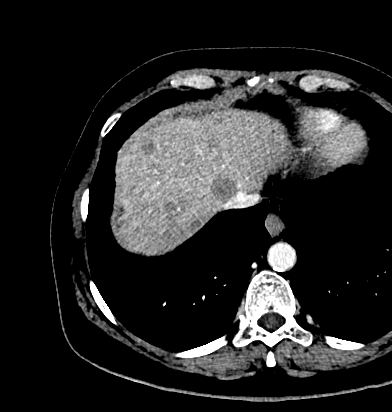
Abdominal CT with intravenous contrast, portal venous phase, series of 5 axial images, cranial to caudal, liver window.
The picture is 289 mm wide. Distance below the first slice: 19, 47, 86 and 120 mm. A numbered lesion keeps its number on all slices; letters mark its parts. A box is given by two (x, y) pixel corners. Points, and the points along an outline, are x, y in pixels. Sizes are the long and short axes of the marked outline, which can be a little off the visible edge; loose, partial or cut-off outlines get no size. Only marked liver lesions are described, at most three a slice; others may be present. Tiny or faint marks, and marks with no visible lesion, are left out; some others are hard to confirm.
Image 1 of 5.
At least two marked liver lesions are seen on this slice. (1) Round hypoattenuating lesion, 20 by 18 mm, in the liver, within (211, 176)-(236, 201). (2) 10 by 10 mm round hypoattenuating lesion in the right liver lobe, anteriorly, within (142, 141)-(154, 153). Lesion 1 is hypoattenuating to the liver parenchyma by about 30 HU (70 versus 100 HU).
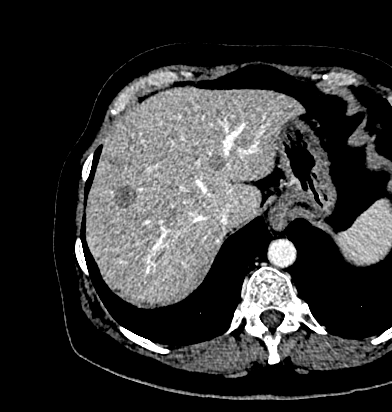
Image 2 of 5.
This slice shows three marked liver lesions. (3) Hypoattenuating, poorly enhancing focal lesion, 17 by 16 mm, in the right hepatic lobe, within (114, 186)-(136, 207). (4) 11 by 11 mm rounded hypoattenuating lesion in the liver, within (210, 156)-(224, 169). (5) Hypoattenuating lesion in the right liver lobe, at (173, 213). This slice passes near its lower end. Lesion 3 is hypoattenuating to the liver parenchyma by about 35 HU (55 versus 90 HU).
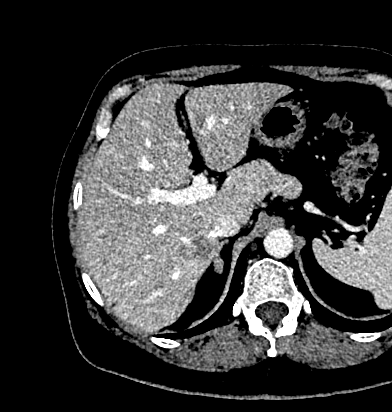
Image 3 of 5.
(6) A rounded hypoattenuating lesion is seen in the right liver lobe; it measures about 17 by 14 mm on this slice. It measures about 65 HU against about 90 HU in the liver around it. Its bounding box is (193, 238)-(211, 259).
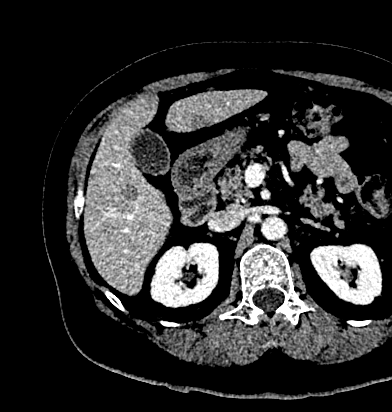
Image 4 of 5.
(7) This slice shows a round hypoattenuating lesion in the right liver lobe, about 13 by 12 mm. It is hypoattenuating to the liver parenchyma by about 30 HU (65 versus 95 HU). Its bounding box is (121, 184)-(138, 200).
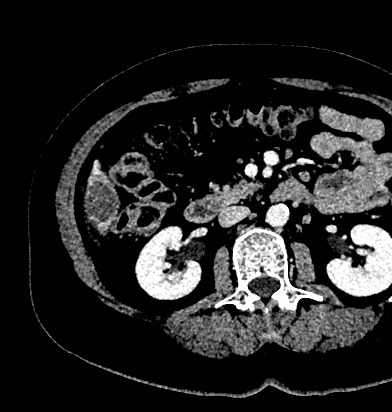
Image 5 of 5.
(8) This slice shows a rounded lesion in the right hepatic lobe, about 30 by 26 mm. Its bounding box is (84, 182)-(118, 221).
Conclusion: More than 15 liver lesions are marked in the scan. The largest spans 27 mm transverse, 30 mm anteroposterior and 29 mm craniocaudal, volume about 11 mL.